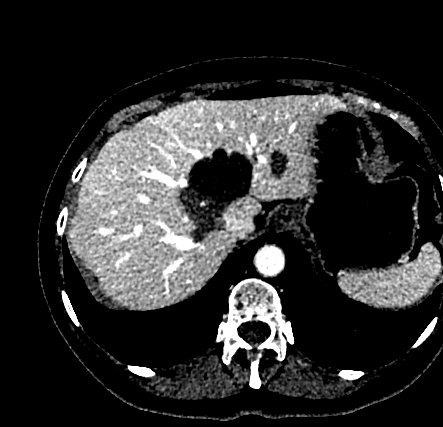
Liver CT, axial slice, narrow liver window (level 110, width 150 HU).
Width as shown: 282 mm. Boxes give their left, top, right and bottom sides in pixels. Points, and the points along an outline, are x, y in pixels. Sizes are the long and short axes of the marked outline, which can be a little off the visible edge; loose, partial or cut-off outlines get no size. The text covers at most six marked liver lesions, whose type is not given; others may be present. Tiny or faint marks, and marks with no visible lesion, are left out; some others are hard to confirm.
Two marked liver lesions are seen on this slice. (1) 61 by 38 mm hypoattenuating focal lesion in the liver, within left=182, top=149, right=251, bottom=239. (2) Ovoid hypoattenuating lesion, 17 by 12 mm, in the left liver lobe, within left=270, top=151, right=288, bottom=177. Lesion 1's attenuation is heterogeneous. It is well defined.